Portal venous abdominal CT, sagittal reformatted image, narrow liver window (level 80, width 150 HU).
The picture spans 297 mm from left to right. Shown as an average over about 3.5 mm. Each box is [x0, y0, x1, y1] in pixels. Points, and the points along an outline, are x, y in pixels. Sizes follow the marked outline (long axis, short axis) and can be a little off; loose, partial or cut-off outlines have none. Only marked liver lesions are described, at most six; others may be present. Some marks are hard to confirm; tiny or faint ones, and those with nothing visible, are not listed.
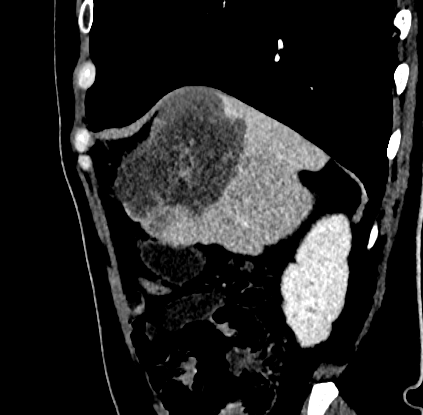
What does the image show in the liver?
There is a poorly enhancing, hypoattenuating lesion in the right lobe, subcapsular, measuring about 108 by 73 mm.
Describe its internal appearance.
It is hypoattenuating to the liver parenchyma by about 50 HU (45 versus 95 HU).
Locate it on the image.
Its bounding box is [117, 86, 245, 231].